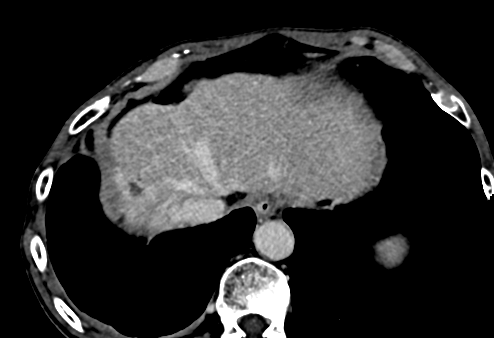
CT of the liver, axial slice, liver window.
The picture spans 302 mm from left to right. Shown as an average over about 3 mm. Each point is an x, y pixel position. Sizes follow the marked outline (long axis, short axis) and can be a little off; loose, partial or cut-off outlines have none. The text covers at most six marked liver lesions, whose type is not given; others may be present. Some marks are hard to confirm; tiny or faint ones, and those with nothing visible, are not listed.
{"findings": "There is a hypoattenuating lesion in the right hepatic lobe, measuring about 10 by 6 mm.", "position": "It lies at (134, 190).", "impression": "Hypoattenuating lesion in the right hepatic lobe, up to 1.0 cm here."}